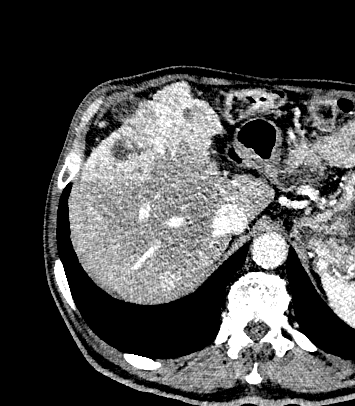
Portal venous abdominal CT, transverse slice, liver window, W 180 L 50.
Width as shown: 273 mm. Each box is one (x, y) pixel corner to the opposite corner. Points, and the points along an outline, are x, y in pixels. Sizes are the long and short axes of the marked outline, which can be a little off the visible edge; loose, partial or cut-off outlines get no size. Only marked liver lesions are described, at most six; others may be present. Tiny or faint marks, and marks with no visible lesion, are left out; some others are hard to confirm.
{"findings": "At least two marked liver lesions are seen on this slice. (1) Hypoattenuating focal lesion, 18 x 16 mm, in the right liver lobe, outline 119,138 124,138 130,148 127,157 123,160 115,158 111,153 111,146 113,142. (2) Lesion, in the left hepatic lobe, at (195, 113).", "appearance": "Lesion 1 is hypoattenuating to the liver parenchyma by about 65 HU (30 versus 95 HU).", "impression": "Multiple liver lesions in both lobes."}